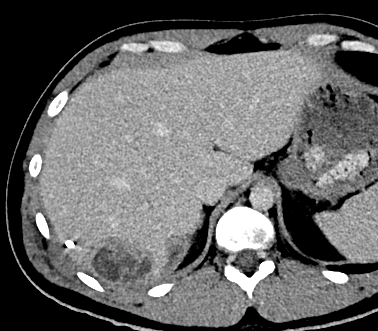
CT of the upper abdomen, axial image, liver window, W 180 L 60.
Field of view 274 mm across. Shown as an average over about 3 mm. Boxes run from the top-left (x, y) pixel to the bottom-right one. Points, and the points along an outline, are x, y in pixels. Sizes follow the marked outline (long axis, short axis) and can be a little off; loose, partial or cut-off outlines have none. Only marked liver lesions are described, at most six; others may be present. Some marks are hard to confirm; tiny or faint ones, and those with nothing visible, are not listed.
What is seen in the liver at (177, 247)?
Oval hypoattenuating lesion mostly in the right hepatic lobe, abutting the liver capsule, about 26 x 19 mm. It measures about 55 HU against about 80 HU in the liver around it.
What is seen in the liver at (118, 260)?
Ovoid hypoattenuating mass in the right hepatic lobe, posteriorly, about 43 x 32 mm. Its attenuation is about 40 HU; the adjacent liver is about 75 HU.